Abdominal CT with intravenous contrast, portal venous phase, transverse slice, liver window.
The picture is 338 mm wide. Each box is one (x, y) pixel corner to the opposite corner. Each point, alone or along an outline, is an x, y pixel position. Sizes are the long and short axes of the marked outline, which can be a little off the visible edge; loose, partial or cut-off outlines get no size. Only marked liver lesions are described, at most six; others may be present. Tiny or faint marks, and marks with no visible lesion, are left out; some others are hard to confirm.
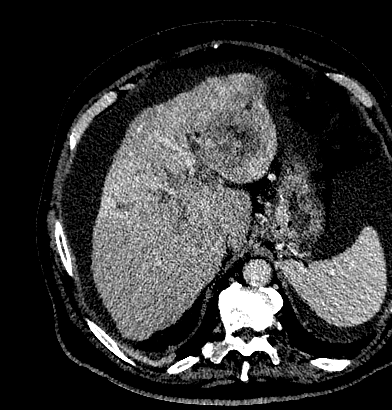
On this image: This slice shows two marked liver lesions. (1) Large hypoattenuating lesion in the left lobe, at (232, 140). (2) Hypoattenuating lesion in the liver, at (181, 218). Lesion 1 is hypoattenuating to the liver parenchyma by about 20 HU (65 versus 85 HU).
Conclusion: Two liver lesions on this slice.